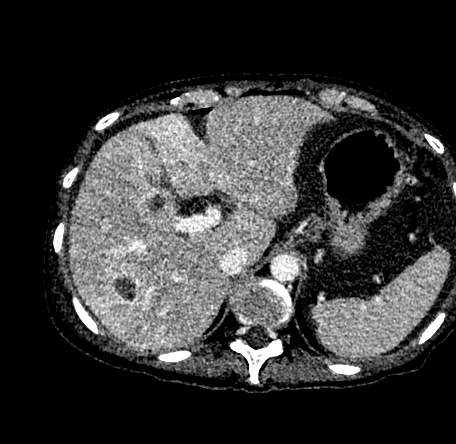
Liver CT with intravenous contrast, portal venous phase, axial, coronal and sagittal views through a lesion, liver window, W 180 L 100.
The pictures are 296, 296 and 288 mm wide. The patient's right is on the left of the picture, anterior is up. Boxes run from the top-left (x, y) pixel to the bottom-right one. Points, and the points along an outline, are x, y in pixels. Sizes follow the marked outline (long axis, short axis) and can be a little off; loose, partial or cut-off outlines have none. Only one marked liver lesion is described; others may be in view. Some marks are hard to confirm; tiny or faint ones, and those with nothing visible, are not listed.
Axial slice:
This slice shows a poorly enhancing, hypoattenuating lesion in the right hepatic lobe, toward the back, about 1.6 x 1.2 cm. It is hypoattenuating to the liver parenchyma by about 65 HU (60 versus 125 HU). It is well circumscribed. Its edge follows 123,277 129,278 134,284 134,296 131,299 122,296 115,287 114,284 116,280.
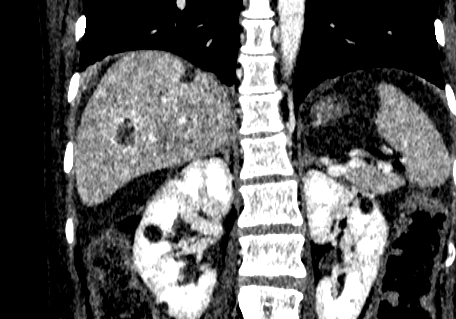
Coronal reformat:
1.6 x 1.2 cm. Its edge follows 125,120 128,120 129,124 133,128 134,139 131,144 121,144 116,139 117,128.
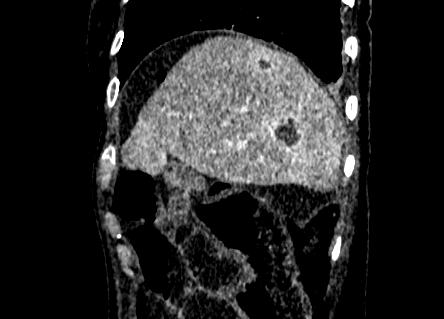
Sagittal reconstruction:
1.7 x 1.5 cm. Its edge follows 289,120 293,120 298,136 298,139 294,144 285,144 276,135 276,130 279,126 284,125.
Conclusion: The lesion is 1.4 x 1.6 x 1.7 cm in extent (transverse x anteroposterior x craniocaudal), about 1.5 mL.